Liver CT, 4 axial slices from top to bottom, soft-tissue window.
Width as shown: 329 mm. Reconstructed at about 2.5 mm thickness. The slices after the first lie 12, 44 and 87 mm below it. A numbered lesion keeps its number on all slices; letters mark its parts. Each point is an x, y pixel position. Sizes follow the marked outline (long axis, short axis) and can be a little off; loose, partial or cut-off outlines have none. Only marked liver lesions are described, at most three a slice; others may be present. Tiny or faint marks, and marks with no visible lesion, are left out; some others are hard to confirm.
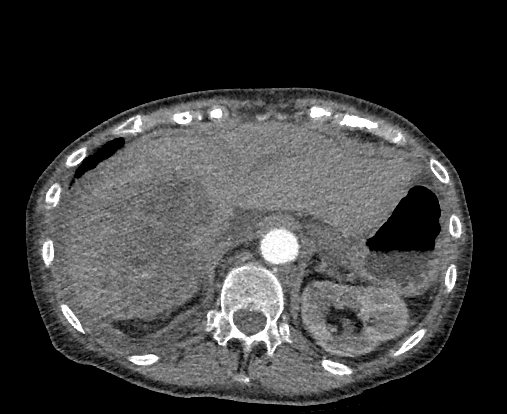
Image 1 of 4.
(1) A large lobulated lesion is seen mainly in the right lobe. It could be a cluster of lesions or two adjacent lesions that have merged. Location on the image: (164, 209).
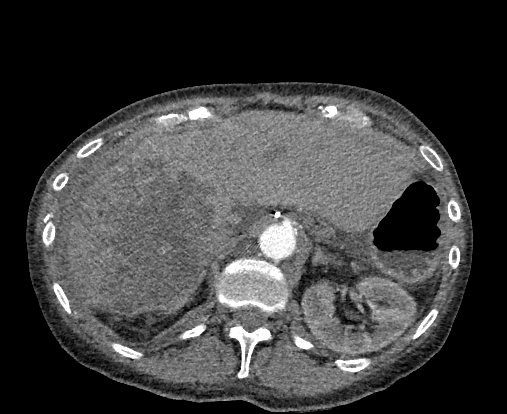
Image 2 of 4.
(1) A large mass lesion is seen mostly in the right hepatic lobe. Location on the image: (158, 215).
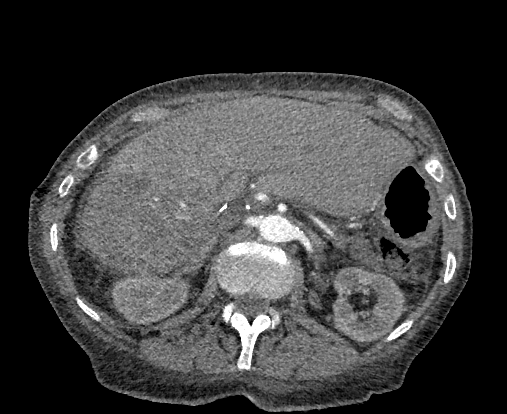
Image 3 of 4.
This slice shows two marked areas that join into one lesion outside it. (1a) Part mostly in the right hepatic lobe, at (167, 244). It is larger on the slices above. (1b) Part, in the right liver lobe, at (131, 188). This slice passes near its lower end.
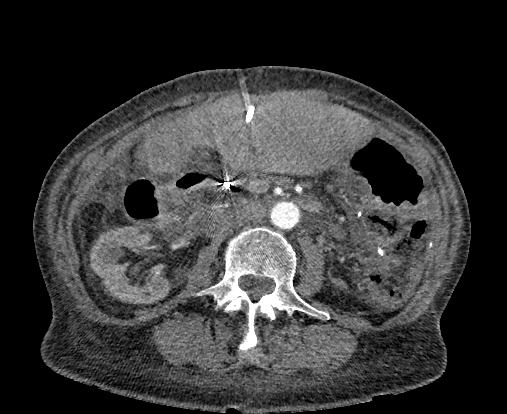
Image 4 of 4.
No focal liver lesion is marked on this slice.
Conclusion: Marked liver lesions in the right lobe, with areas that join one another between slices.